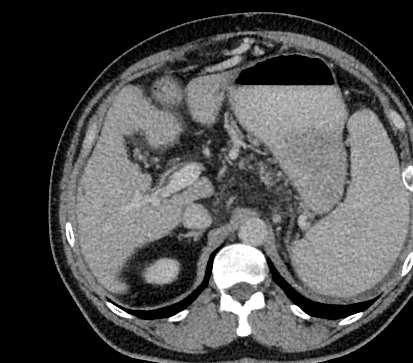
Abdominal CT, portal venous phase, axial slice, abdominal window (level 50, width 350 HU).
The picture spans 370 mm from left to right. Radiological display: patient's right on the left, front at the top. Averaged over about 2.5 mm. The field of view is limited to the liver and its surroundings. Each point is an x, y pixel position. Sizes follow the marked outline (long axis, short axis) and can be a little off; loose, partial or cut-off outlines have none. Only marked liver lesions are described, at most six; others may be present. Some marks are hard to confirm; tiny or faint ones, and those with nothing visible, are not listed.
Hypoattenuating lesion in the liver, about 0.4 cm. At this size it is too small to characterize. It lies at (83, 192).